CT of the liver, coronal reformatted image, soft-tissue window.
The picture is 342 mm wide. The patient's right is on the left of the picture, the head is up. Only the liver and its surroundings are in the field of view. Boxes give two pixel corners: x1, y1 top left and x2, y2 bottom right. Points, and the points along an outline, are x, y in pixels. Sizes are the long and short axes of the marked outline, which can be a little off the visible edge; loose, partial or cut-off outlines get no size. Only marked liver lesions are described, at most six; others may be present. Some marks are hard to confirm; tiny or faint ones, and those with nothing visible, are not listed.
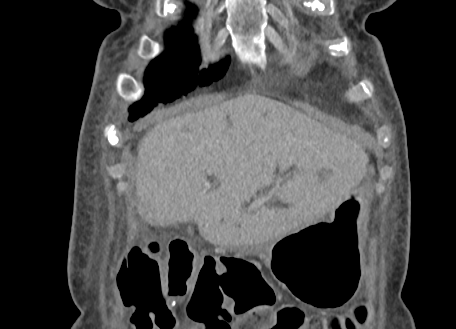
This plane shows a round hypoattenuating lesion in the left lobe, about 12 by 12 mm. Its attenuation is about 50 HU; the adjacent liver is about 85 HU. Its bounding box is x1=317 y1=168 x2=331 y2=182.